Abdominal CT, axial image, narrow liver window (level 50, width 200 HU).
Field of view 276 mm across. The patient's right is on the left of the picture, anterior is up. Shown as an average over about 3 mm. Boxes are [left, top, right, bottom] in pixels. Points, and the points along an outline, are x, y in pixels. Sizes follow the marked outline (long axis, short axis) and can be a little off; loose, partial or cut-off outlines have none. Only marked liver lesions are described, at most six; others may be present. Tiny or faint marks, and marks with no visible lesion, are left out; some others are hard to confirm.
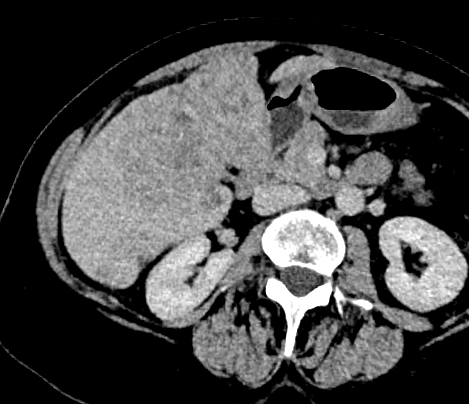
{"findings": "Hypoattenuating focal lesion in the right hepatic lobe, posteriorly, about 7 mm. It is too small to characterize.", "position": "Its bounding box is [96, 269, 107, 278].", "impression": "Hypoattenuating focal lesion in the right hepatic lobe, up to 7 mm here."}